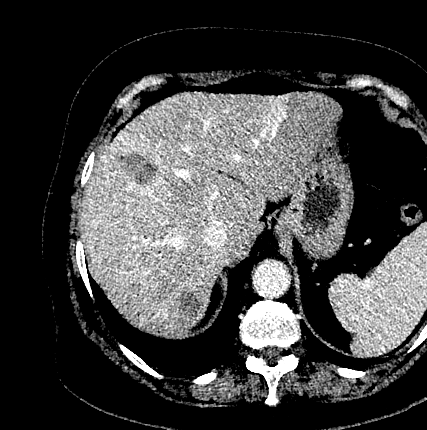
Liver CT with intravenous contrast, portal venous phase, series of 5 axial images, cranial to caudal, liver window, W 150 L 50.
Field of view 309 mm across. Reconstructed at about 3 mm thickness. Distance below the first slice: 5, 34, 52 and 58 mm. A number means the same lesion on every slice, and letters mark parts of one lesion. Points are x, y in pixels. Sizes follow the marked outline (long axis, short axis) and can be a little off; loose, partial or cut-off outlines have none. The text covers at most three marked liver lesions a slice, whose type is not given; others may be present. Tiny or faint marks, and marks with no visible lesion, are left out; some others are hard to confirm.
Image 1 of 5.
This slice shows two marked liver lesions. (1) Poorly enhancing, hypoattenuating mass lesion, 30 by 19 mm, mainly in the right lobe, at (140, 168). (2) Hypoattenuating lesion, 20 by 17 mm, in the right liver lobe, posteriorly, at (190, 303). Lesion 1 measures about 50 HU against about 85 HU in the liver around it.
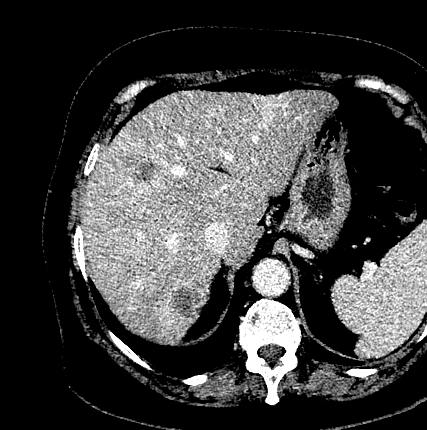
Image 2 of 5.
Two focal liver lesions are marked on this slice. (2) Round hypoattenuating, poorly enhancing lesion, 23 by 21 mm, in the right liver lobe, toward the back, at (186, 301). (1) Poorly enhancing, hypoattenuating focal lesion, mainly in the right lobe, at (143, 171). Lesion 2 is hypoattenuating to the liver parenchyma by about 30 HU (45 versus 75 HU).
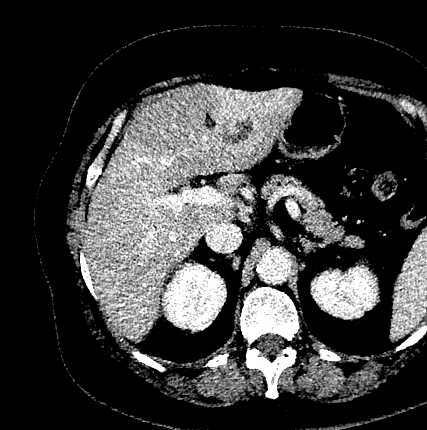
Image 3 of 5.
(3) An ovoid hypoattenuating focal lesion is seen in the left hepatic lobe; it measures about 24 by 18 mm on this slice. Its attenuation is about 45 HU; the adjacent liver is about 80 HU. It enhances only in part, measuring from about 15 to 90 HU.
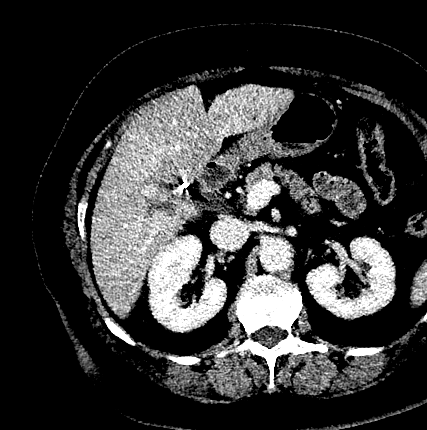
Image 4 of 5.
(4) There is a poorly enhancing, hypoattenuating lesion in the right hepatic lobe. Its attenuation is about 40 HU; the adjacent liver is about 80 HU. Location on the image: (164, 204).
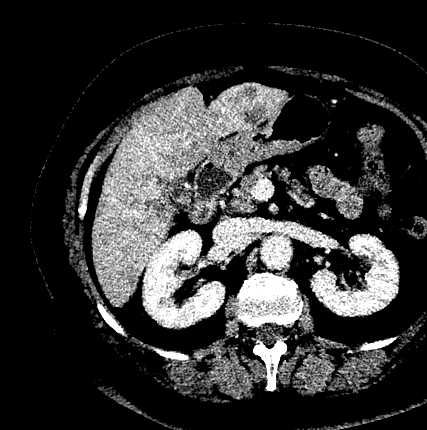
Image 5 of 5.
Two focal liver lesions are marked on this slice. (4) Hypoattenuating lesion, in the right hepatic lobe, at (161, 207). (5) Hypoattenuating lesion, in the left liver lobe, at (252, 116). Lesion 4 is hypoattenuating to the liver parenchyma by about 25 HU (50 versus 75 HU).
Impression: These slices show five marked liver lesions in both lobes.